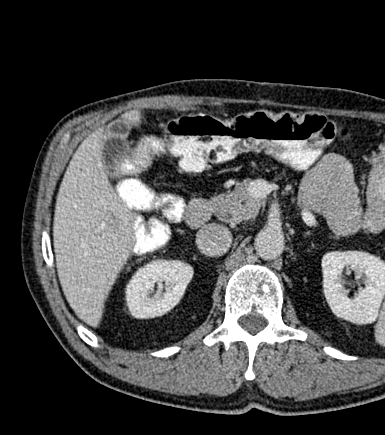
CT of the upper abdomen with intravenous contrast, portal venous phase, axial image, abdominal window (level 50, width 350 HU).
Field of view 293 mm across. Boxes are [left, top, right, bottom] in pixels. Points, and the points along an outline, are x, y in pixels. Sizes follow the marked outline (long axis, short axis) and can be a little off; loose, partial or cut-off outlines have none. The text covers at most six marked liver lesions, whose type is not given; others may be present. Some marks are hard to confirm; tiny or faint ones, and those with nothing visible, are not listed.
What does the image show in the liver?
Round hypoattenuating lesion in the right hepatic lobe, about 11 by 9 mm.
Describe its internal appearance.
It measures about 85 HU against about 110 HU in the liver around it.
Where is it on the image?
Its edge follows 111,215 115,216 118,220 118,225 116,228 112,228 107,224 107,221.